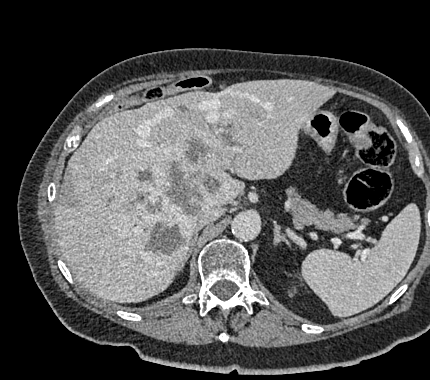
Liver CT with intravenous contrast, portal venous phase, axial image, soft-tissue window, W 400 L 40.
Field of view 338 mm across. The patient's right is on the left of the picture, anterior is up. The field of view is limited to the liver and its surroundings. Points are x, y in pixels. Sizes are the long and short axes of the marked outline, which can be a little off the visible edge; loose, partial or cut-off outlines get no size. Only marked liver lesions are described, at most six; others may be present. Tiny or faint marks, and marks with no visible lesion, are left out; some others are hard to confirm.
Description: Two focal liver lesions are marked on this slice. (1) Large hypoattenuating mass lesion, in the liver, at (158, 231). (2) 20 by 17 mm hypoattenuating lesion in the right hepatic lobe, at (68, 199). Lesion 1 measures about 70 HU against about 115 HU in the liver around it. It enhances only in part, measuring from about 20 to 140 HU. It may consist of adjoining lesions.
Impression: Multiple liver lesions in both lobes.